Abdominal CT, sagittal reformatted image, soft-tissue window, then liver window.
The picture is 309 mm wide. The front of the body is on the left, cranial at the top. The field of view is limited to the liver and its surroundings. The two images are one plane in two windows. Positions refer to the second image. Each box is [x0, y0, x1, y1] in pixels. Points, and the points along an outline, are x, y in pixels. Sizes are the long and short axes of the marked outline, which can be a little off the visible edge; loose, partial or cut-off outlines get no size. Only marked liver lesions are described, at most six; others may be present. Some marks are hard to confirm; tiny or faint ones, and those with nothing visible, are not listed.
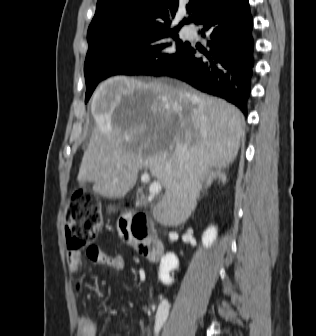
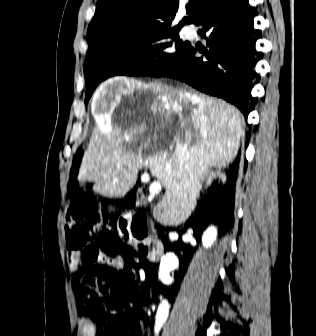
Description: A lobulated hypoattenuating mass lesion is seen in the liver; it measures about 111 by 69 mm overall on this plane. Its attenuation is about 50 HU; the adjacent liver is about 85 HU. It is heterogeneous, ranging from about 20 to 100 HU. Its outline is notched, as when neighboring lesions touch. Outline: 116,78 126,78 139,86 152,86 178,100 195,102 195,122 200,135 197,144 188,146 177,142 169,159 142,159 136,153 125,151 123,143 126,137 118,128 100,132 105,123 99,122 97,115 93,114 98,88.
Conclusion: Lobulated hypoattenuating mass lesion in the liver, up to 11.1 cm here.